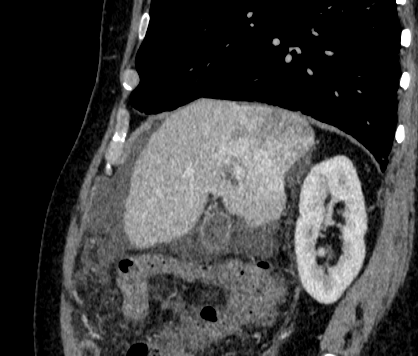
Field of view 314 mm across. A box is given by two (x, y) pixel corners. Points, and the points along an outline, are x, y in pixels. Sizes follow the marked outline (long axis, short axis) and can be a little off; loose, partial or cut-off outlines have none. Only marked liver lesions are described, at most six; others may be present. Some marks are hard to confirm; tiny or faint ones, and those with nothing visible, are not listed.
Portal venous abdominal CT, sagittal reformatted image, soft-tissue window.
{"findings": "This plane shows a large hypoattenuating mass mostly in the right hepatic lobe, subcapsular.", "appearance": "It is hypoattenuating to the liver parenchyma by about 25 HU (95 versus 120 HU). It enhances unevenly, from about 60 to 130 HU.", "position": "(285, 136).", "impression": "Large hypoattenuating mass mostly in the right hepatic lobe on this plane."}